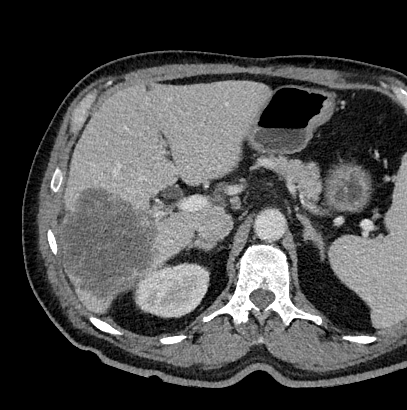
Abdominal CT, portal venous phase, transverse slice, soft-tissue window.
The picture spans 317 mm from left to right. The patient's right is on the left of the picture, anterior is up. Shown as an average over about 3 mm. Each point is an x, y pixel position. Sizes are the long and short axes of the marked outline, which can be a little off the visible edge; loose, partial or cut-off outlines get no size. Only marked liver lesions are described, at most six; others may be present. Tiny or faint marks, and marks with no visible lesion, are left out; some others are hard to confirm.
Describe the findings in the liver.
This slice shows a round hypoattenuating mass lesion in the right lobe, about 88 x 76 mm.
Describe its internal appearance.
Its attenuation is about 30 HU; the adjacent liver is about 95 HU.